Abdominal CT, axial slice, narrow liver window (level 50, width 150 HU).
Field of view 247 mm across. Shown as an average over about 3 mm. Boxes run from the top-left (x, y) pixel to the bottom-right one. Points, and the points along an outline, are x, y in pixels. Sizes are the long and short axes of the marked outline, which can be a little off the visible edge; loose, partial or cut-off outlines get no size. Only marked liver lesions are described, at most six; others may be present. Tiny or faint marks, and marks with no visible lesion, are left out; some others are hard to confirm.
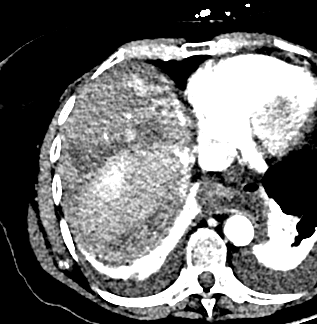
Description: There is a large heterogeneous lesion mostly in the right hepatic lobe. Its attenuation is heterogeneous, from about 35 to 115 HU. It lies at (117, 195).
IMPRESSION: Large heterogeneous lesion mostly in the right hepatic lobe.